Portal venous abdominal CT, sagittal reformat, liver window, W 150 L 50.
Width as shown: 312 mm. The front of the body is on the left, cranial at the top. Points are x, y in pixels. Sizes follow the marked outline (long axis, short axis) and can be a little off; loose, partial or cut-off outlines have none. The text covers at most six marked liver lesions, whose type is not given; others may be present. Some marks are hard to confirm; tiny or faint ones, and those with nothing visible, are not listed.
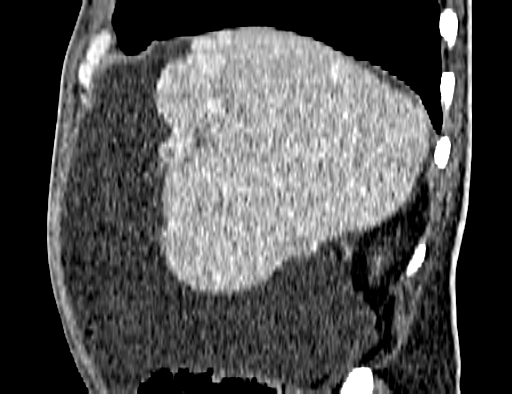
On this image: Slightly hyperattenuating focal lesion in the right hepatic lobe, abutting the liver capsule. It measures about 95 HU against about 80 HU in the liver around it. It lies at (208, 41).
Impression: Slightly hyperattenuating focal lesion in the right hepatic lobe on this plane.